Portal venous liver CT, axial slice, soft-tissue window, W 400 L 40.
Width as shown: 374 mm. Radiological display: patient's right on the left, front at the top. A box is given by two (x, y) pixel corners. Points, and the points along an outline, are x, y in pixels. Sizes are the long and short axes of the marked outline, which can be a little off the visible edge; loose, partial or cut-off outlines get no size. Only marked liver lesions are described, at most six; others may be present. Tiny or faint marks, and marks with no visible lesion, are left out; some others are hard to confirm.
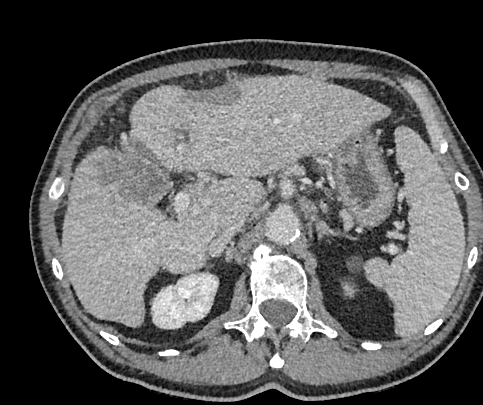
- Findings: This slice shows two marked areas that join into one lesion outside it. (1a) Large hypoattenuating, poorly enhancing part in the right hepatic lobe, at (134, 179). (1b) 43 x 17 mm poorly enhancing, hypoattenuating part mostly in the left hepatic lobe, subcapsular, within (185, 82)-(240, 104).
- Appearance: Part 1a's attenuation is about 50 HU; the adjacent liver is about 90 HU.